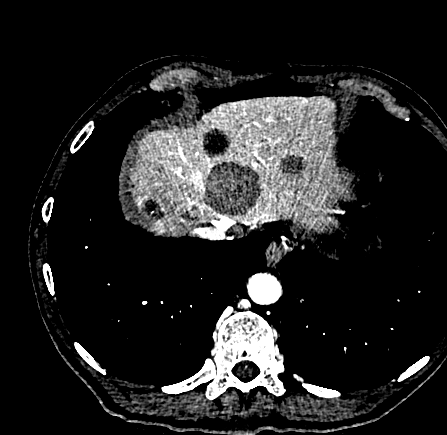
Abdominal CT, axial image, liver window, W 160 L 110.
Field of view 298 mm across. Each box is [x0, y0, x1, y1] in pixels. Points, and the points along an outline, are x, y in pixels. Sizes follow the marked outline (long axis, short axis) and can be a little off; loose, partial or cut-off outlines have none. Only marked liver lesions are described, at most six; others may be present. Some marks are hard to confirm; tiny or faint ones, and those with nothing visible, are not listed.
{"findings": "Four marked liver lesions are seen on this slice. (1) Rounded hypoattenuating lesion, 3.9 x 3.8 cm, mostly in the left hepatic lobe, outline 220,162 233,162 250,167 258,177 259,194 256,201 242,214 229,215 218,212 213,209 205,199 208,176 212,168. (2) Hypoattenuating lesion in the liver, abutting the liver capsule, at (149, 213). (3) 1.8 x 1.7 cm hypoattenuating lesion in the left hepatic lobe, outline 213,130 221,131 225,135 228,142 225,151 217,155 209,155 204,149 204,136. (4) Rounded hypoattenuating lesion, 1.7 x 1.4 cm, in the left liver lobe, outline 289,155 300,157 303,162 304,168 298,176 285,174 280,168 282,159.", "appearance": "Lesion 1 is hypoattenuating to the liver parenchyma by about 60 HU (85 versus 145 HU). Its margin is well defined.", "impression": "Multiple liver lesions. All are hypoattenuating to the liver."}